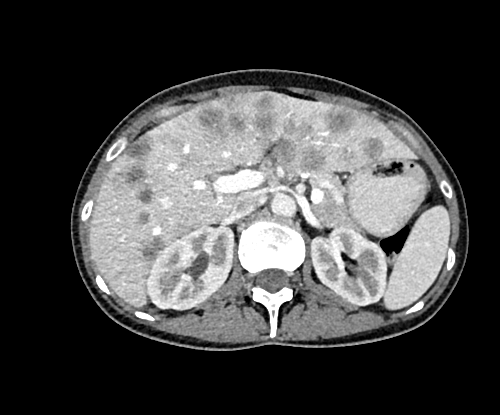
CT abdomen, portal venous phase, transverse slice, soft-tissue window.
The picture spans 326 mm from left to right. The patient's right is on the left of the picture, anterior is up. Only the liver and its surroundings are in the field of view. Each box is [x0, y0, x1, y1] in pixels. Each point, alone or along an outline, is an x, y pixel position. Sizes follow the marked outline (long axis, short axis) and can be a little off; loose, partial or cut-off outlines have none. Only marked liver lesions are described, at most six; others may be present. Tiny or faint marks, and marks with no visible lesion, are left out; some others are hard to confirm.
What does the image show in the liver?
There are at least seven marked areas on this slice; they are parts of at least five liver lesions. (1) Large hypoattenuating lesion, in the liver, at (273, 123). (2) Hypoattenuating lesion, in the right liver lobe, at (137, 150). This slice passes near its upper end. (3a) Hypoattenuating part, in the left liver lobe, at (336, 122). (3b) Hypoattenuating part, 1.7 x 1.6 cm, in the left liver lobe, within [360, 137, 382, 162]. (4) Oval hypoattenuating lesion in the right hepatic lobe, at (151, 251). It is larger on the slices above. (3c) Hypoattenuating part in the liver, at (347, 155).
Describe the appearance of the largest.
Lesion 1 is hypoattenuating to the liver parenchyma by about 40 HU (105 versus 145 HU). It enhances unevenly, from about 60 to 145 HU. It may consist of adjoining lesions.